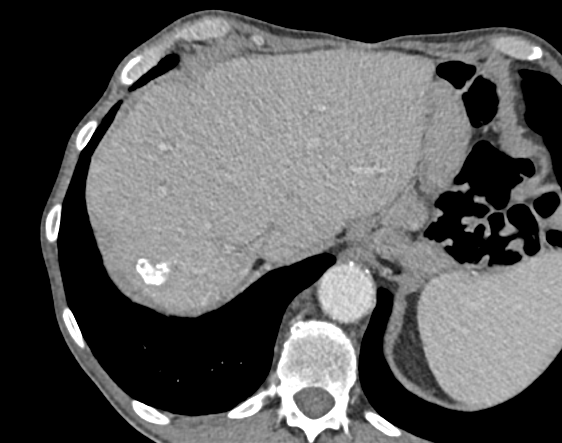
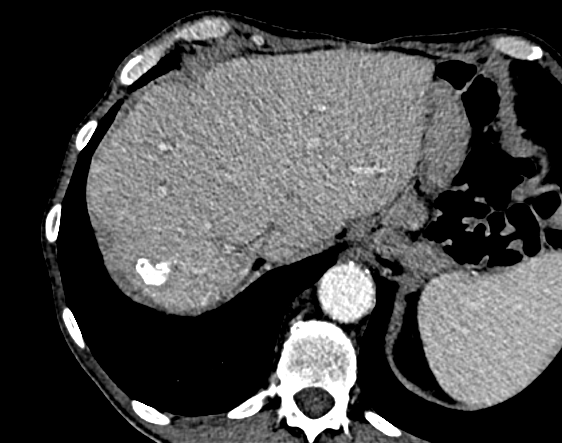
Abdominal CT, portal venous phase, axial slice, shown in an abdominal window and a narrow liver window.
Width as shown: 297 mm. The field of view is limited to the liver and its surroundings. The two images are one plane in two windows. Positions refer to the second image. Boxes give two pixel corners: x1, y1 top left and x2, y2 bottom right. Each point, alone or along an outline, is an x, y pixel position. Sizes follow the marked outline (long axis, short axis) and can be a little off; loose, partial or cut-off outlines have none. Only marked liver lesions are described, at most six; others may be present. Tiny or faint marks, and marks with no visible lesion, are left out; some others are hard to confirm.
- Findings: Hyperattenuating lesion in the right lobe, about 20 x 15 mm.
- Appearance: It is hyperattenuating to the liver parenchyma by about 145 HU (235 versus 90 HU). A markedly hyperattenuating focus of over 500 HU lies within it at (157, 279).
- Position: It lies within x1=134 y1=256 x2=169 y2=286.
- Impression: Hyperattenuating lesion in the right lobe, 2.0 cm on this slice.